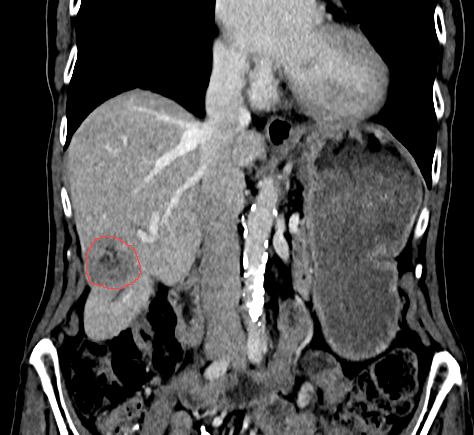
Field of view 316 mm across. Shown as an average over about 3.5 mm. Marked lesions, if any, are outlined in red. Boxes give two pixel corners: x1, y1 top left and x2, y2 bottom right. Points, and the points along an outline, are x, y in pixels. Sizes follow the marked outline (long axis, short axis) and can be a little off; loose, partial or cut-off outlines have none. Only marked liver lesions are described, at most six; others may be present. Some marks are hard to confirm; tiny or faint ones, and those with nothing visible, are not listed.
Liver CT, portal venous phase, coronal reconstruction, narrow liver window (level 80, width 160 HU).
A hypoattenuating mass lesion is seen in the right liver lobe; it measures about 38 by 34 mm on this plane. It measures about 70 HU against about 90 HU in the liver around it.